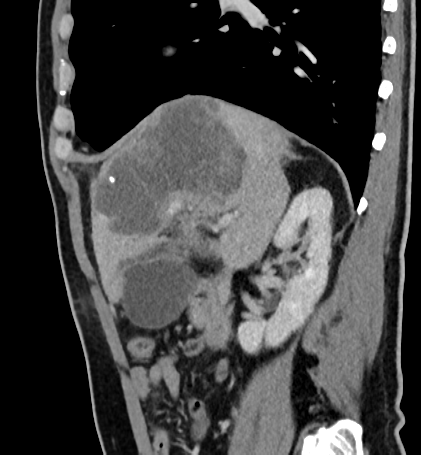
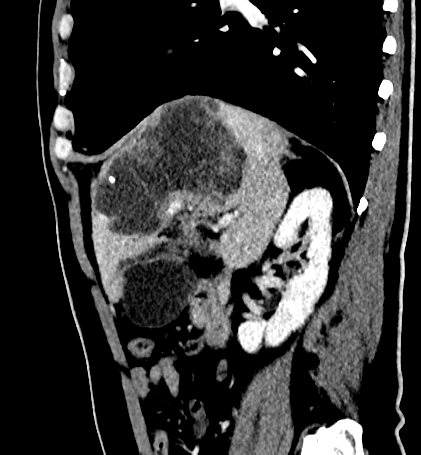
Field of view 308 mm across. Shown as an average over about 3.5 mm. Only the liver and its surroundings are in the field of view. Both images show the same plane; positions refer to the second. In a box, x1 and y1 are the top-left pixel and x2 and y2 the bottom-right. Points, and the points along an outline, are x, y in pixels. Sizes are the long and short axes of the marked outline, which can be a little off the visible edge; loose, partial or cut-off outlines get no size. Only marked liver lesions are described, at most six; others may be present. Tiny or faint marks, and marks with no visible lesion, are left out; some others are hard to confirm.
Abdominal CT, portal venous phase, sagittal reformat, shown in an abdominal window and a narrow liver window.
{"findings": "Lobulated hypoattenuating lesion in the liver, subcapsular, about 12.1 x 8.5 cm overall.", "appearance": "It is hypoattenuating to the liver parenchyma by about 55 HU (35 versus 90 HU). It may consist of adjoining lesions. A markedly hyperattenuating focus of over 300 HU lies within it at (111, 178).", "position": "It lies within x1=94 y1=97 x2=246 y2=234.", "impression": "Lobulated hypoattenuating lesion in the liver, up to 12.1 cm here."}